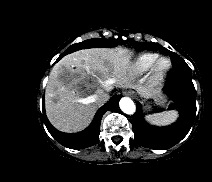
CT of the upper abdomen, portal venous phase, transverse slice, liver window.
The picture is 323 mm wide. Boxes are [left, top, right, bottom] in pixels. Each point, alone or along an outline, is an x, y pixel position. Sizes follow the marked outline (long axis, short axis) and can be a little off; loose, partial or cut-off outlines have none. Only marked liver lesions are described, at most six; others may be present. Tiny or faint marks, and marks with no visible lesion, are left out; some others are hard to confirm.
Description: Two marked liver lesions are seen on this slice. (1) Large lobulated hypoattenuating lesion, in the liver, at (82, 82). (2) Rounded hypoattenuating lesion, 12 by 10 mm, in the right liver lobe, within [52, 96, 58, 102]. Lesion 1 measures about 85 HU against about 110 HU in the liver around it. It could be a cluster of lesions or two adjacent lesions that have merged.
Conclusion: Two liver lesions in both lobes on this slice.